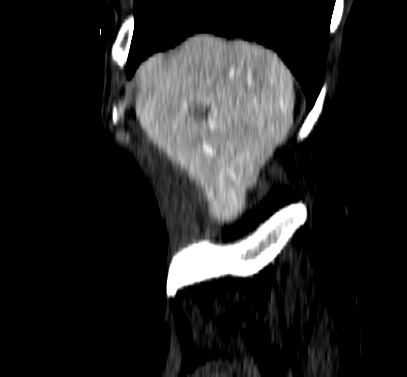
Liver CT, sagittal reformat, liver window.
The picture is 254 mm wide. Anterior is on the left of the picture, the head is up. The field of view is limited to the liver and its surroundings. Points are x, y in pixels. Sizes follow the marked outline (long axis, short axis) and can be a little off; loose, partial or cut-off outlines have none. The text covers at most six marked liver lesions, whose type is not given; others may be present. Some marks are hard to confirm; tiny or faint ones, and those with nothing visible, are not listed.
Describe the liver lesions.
This plane shows a round hypoattenuating lesion in the liver, about 12 x 11 mm.
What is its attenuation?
Its attenuation is about 100 HU; the adjacent liver is about 135 HU.
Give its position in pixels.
It lies at (200, 111).